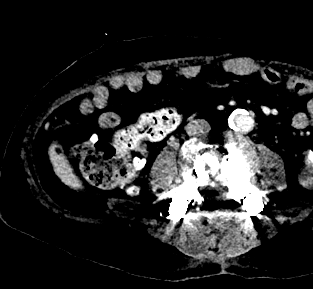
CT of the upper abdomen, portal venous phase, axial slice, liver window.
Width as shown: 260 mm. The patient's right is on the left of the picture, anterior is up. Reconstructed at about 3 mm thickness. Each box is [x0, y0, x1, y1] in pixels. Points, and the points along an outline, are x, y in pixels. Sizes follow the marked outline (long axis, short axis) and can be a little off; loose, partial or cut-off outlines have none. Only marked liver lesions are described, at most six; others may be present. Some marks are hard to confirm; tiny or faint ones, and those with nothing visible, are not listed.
- Findings: This slice shows a focal lesion in the right hepatic lobe, subcapsular, about 0.6 cm. It is too small to characterize.
- Position: 55,148 60,148 61,151 59,153 56,153.
- Impression: Focal lesion in the right hepatic lobe, 6 mm on this slice.